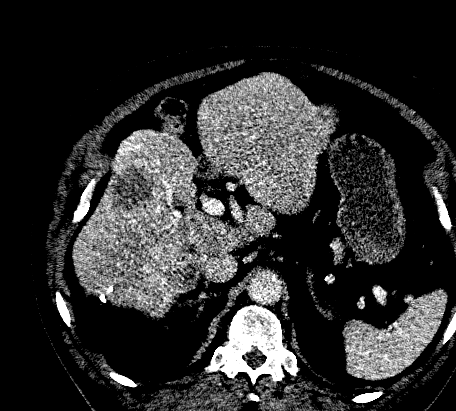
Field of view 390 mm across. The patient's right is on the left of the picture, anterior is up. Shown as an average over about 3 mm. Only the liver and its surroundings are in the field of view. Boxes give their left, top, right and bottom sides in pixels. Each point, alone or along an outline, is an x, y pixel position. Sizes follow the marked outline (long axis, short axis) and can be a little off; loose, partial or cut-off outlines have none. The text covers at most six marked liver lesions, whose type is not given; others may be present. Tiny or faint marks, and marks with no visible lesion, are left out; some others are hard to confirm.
Liver CT, portal venous phase, axial slice, liver window, W 150 L 80.
- Findings: This slice shows two marked liver lesions. (1) 41 by 35 mm round hypoattenuating, poorly enhancing lesion mostly in the right hepatic lobe, outline (132, 166) (143, 168) (152, 179) (153, 187) (152, 196) (149, 200) (143, 204) (128, 210) (115, 206) (113, 204) (111, 184) (116, 176) (120, 174) (126, 168). (2) Hypoattenuating mass mostly in the right hepatic lobe, at (181, 271).
- Appearance: Lesion 1 is hypoattenuating to the liver parenchyma by about 45 HU (50 versus 95 HU).
- Impression: Two liver lesions in the right lobe on this slice.